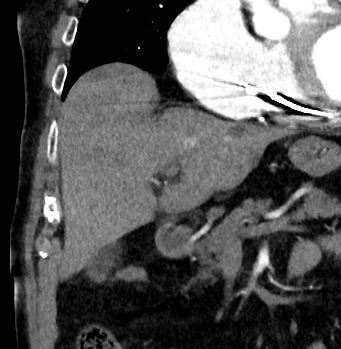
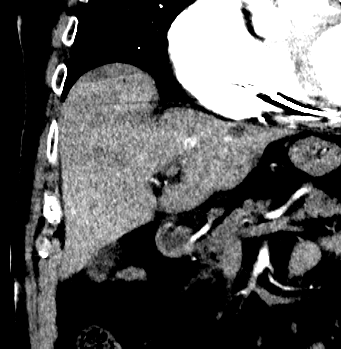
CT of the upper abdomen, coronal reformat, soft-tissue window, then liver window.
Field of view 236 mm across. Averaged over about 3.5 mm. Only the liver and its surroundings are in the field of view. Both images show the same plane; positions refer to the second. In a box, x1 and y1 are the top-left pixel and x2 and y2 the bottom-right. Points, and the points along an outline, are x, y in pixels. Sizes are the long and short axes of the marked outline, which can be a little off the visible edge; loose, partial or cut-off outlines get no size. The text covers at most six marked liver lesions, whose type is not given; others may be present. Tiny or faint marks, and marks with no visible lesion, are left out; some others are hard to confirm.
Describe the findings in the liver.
There is a hypoattenuating focal lesion in the liver, measuring about 11 x 8 mm.
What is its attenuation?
Its attenuation is about 5 HU; the adjacent liver is about 55 HU.
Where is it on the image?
Location on the image: x1=231 y1=124 x2=244 y2=136.